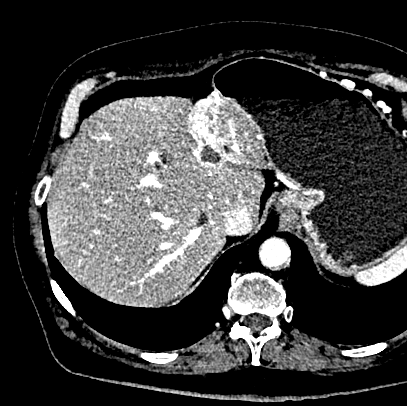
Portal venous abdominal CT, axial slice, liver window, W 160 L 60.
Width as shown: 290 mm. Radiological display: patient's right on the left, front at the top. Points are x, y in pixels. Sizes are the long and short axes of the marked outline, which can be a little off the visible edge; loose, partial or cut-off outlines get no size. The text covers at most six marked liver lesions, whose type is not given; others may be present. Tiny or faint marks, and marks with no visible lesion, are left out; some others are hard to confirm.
There is a hypoattenuating lesion in the liver, measuring about 13 by 8 mm. It is hypoattenuating to the liver parenchyma by about 55 HU (40 versus 95 HU). Its margin is well defined. It lies at (208, 155).